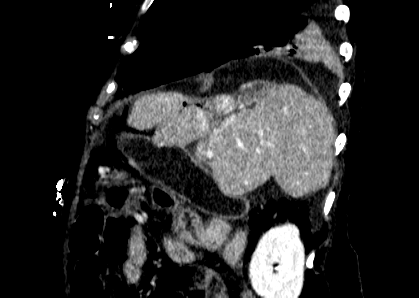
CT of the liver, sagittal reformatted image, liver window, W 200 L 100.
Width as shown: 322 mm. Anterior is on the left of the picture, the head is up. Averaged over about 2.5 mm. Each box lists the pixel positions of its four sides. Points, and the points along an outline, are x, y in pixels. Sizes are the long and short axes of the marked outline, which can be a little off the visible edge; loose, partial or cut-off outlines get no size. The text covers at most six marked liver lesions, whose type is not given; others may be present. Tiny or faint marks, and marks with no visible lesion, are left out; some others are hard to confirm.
On this image: A hypoattenuating focal lesion is seen in the right hepatic lobe. It measures about 85 HU against about 115 HU in the liver around it. It lies at (248, 95).
Conclusion: Hypoattenuating focal lesion in the right hepatic lobe on this plane.